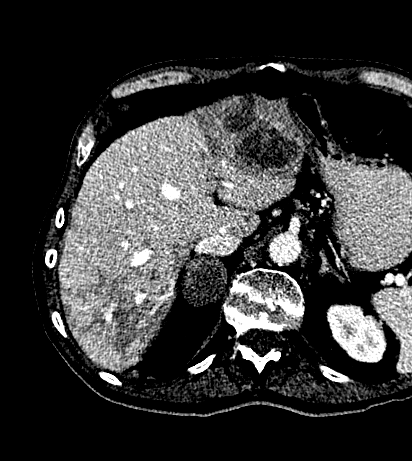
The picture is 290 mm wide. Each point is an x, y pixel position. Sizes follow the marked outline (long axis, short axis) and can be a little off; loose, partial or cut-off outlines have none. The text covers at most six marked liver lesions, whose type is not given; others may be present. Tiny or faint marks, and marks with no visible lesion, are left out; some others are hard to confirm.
Abdominal CT, portal venous phase, axial image, liver window, W 150 L 100.
On this image: A lobulated poorly enhancing, hypoattenuating mass is seen in the left lobe; it measures about 63 x 38 mm overall on this slice. Its attenuation is about 55 HU; the adjacent liver is about 105 HU. It could be a cluster of lesions or two adjacent lesions that have merged.
Impression: Lobulated poorly enhancing, hypoattenuating mass, 6.3 cm, in the left lobe.